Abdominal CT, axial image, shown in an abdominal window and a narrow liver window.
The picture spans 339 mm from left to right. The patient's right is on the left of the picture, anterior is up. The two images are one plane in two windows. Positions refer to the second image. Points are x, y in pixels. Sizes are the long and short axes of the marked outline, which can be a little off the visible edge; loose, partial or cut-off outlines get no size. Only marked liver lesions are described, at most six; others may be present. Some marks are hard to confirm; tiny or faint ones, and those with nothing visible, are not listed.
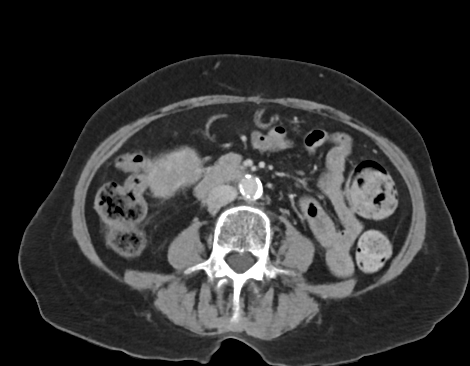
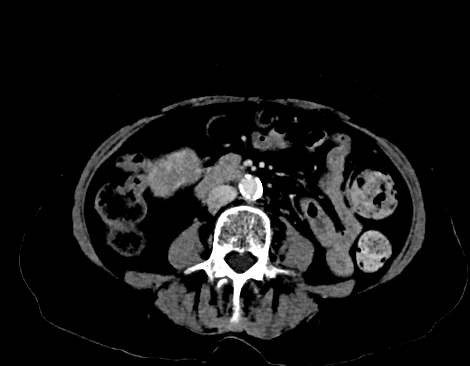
A lesion is seen mostly in the right hepatic lobe. This slice passes near its lower end. Position: (178, 168).